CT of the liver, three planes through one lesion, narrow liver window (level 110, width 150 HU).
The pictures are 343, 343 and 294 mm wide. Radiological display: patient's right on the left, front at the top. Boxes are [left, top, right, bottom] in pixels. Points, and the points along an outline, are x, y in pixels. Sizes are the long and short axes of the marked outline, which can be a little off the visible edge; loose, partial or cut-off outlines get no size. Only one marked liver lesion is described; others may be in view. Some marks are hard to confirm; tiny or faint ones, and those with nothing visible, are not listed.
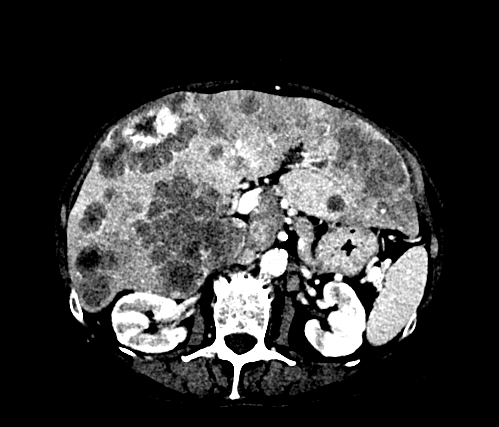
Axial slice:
Oval hypoattenuating lesion in the right liver lobe, about 2.3 x 1.5 cm. Its attenuation is about 80 HU; the adjacent liver is about 135 HU. Its edge follows 93,203 99,203 103,205 105,209 105,217 97,229 87,232 80,228 79,223 86,208.
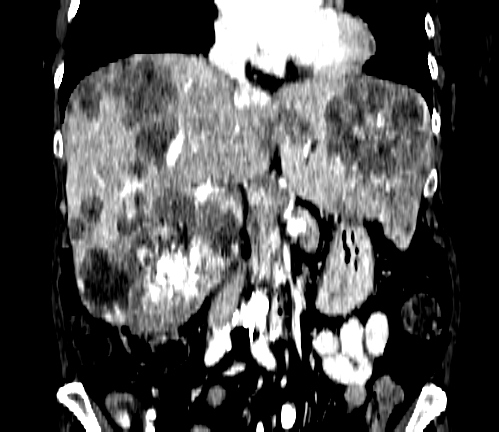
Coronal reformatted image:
3.4 x 1.6 cm overall. Its edge follows 86,196 99,196 99,200 103,201 103,213 99,218 99,222 87,223 84,235 81,236 81,239 73,239 70,230 71,218 80,217 80,205 82,204 82,201 86,200.
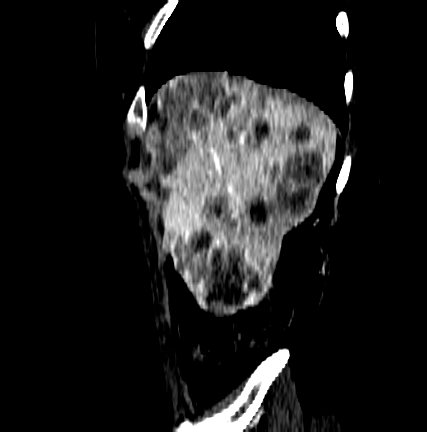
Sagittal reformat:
2.2 x 2.0 cm. Outline: 210,196 226,196 226,200 229,201 230,205 229,222 207,222 207,218 204,217 203,209 205,201 209,201.
Conclusion: The lesion has a longest axial diameter of 23 mm over all slices, spans 30 mm from top to bottom and holds about 5.1 mL.